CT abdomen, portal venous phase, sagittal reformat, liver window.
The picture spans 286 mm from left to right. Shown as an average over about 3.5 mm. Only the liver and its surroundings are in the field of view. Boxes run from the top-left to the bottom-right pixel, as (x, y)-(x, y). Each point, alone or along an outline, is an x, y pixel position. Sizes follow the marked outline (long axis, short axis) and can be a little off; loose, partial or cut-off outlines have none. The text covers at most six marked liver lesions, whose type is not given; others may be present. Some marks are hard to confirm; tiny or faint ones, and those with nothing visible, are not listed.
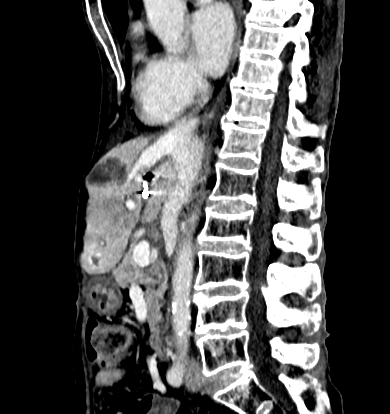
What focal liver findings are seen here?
Two marked liver lesions are seen on this plane. (1) Poorly enhancing, hypoattenuating mass, 30 x 23 mm, in the left hepatic lobe, subcapsular, within (89, 157)-(127, 186). (2) Hypoattenuating lesion in the left liver lobe, at (95, 260).
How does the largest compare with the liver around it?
Lesion 1's attenuation is about 50 HU; the adjacent liver is about 100 HU.